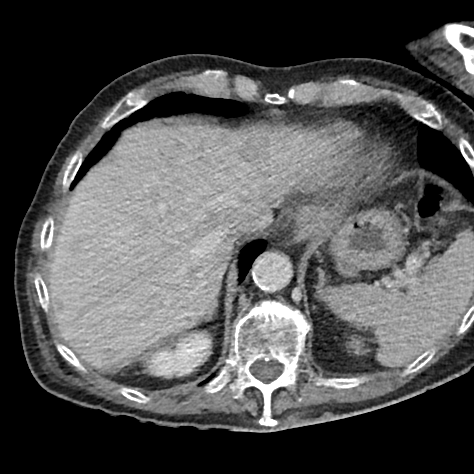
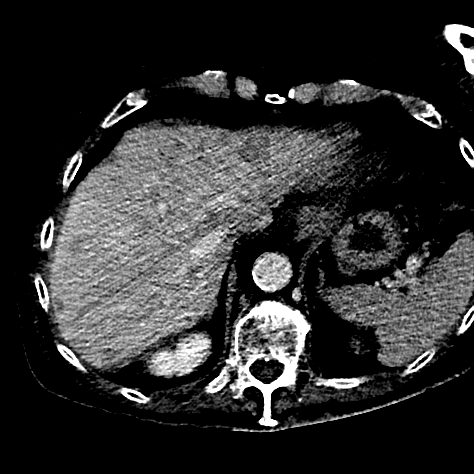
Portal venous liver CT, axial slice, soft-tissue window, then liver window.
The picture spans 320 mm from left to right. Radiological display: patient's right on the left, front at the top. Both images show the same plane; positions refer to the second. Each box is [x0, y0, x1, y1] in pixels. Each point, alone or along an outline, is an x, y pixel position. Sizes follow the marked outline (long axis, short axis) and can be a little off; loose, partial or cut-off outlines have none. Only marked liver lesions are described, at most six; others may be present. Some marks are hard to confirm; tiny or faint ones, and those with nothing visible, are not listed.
On this image: This slice shows at least three marked liver lesions. (1) Slightly hypoattenuating lesion, in the right liver lobe, at (78, 246). This slice passes near its upper end. (2) Mildly hypoattenuating lesion in the left hepatic lobe, at (248, 152). (3) Hypoattenuating lesion, in the right liver lobe, posteriorly, at (110, 355). It is larger on the slices above. Lesion 1's attenuation is about 110 HU; the adjacent liver is about 125 HU.
IMPRESSION: Multiple liver lesions in both lobes. All are hypoattenuating to the liver.